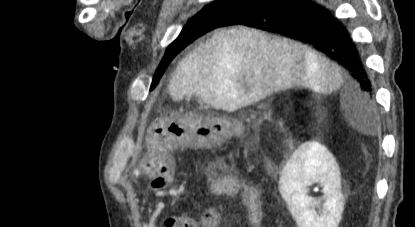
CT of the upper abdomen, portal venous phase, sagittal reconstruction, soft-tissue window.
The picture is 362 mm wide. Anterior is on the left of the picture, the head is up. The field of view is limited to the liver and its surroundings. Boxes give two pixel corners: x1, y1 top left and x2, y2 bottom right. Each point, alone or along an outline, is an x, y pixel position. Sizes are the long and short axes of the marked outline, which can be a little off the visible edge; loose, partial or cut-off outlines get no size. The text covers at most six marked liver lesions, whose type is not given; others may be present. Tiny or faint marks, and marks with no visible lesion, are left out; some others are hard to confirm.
On this image: A hypoattenuating lesion is seen in the liver. Its attenuation is about 75 HU; the adjacent liver is about 120 HU. Location on the image: (242, 80).
Impression: Hypoattenuating lesion in the liver.